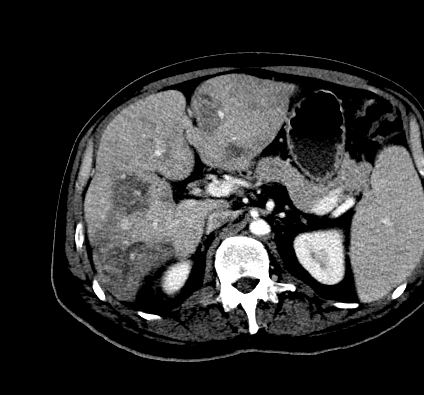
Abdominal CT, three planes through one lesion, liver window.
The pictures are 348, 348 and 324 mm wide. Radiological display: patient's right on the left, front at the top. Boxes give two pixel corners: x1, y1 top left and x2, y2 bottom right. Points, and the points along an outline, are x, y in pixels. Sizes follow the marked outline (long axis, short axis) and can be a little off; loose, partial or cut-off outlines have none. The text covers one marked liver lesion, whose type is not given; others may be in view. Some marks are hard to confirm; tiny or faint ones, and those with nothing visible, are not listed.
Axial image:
This slice shows a hypoattenuating lesion in the left liver lobe, about 1.6 x 1.3 cm. It is hypoattenuating to the liver parenchyma by about 40 HU (60 versus 100 HU). Its edge follows 230,143 234,143 241,146 244,149 244,154 236,158 228,157 226,154 226,147.
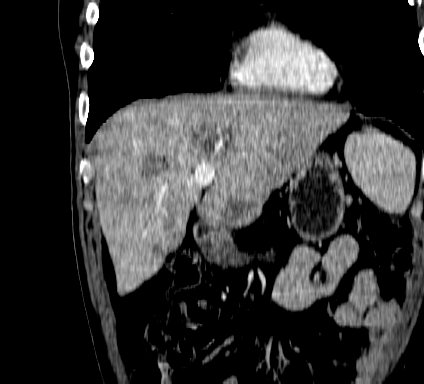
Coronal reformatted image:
1.8 x 1.5 cm. Its outline runs through 229,201 243,201 244,209 241,215 238,216 238,218 228,218 228,216 226,215 225,210.
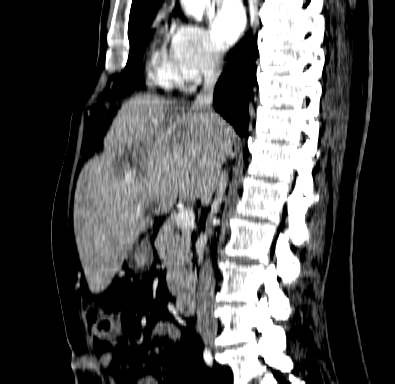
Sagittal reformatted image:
Position: (151, 208).
Impression: Hypoattenuating lesion in the left liver lobe.